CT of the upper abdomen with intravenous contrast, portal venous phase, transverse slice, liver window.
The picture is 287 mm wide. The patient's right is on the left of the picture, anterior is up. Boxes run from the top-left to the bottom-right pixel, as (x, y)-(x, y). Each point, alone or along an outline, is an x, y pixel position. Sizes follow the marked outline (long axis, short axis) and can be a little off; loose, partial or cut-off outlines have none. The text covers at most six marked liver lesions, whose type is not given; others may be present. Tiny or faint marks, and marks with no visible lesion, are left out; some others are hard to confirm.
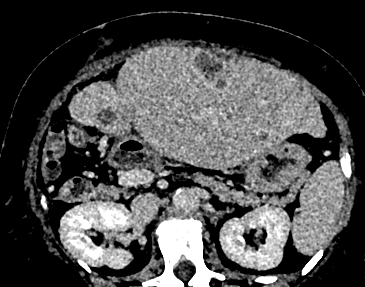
- Findings: Three marked liver lesions are seen on this slice. (1) Lobulated poorly enhancing, hypoattenuating lesion, 3.2 x 1.7 cm overall, in the liver, within (195, 52)-(224, 86). (2) Rounded poorly enhancing, hypoattenuating focal lesion, 1.5 x 1.2 cm, in the liver, within (97, 109)-(115, 124). (3) Hypoattenuating lesion, 0.6 x 0.4 cm, in the liver, within (260, 134)-(266, 139). At this size, lesion 3 is too small to characterize.
- Appearance: Lesion 1 is hypoattenuating to the liver parenchyma by about 35 HU (45 versus 80 HU). Its outline is notched, as when neighboring lesions touch.
- Impression: Three liver lesions, the largest 3.2 cm on this slice. All are hypoattenuating to the liver.